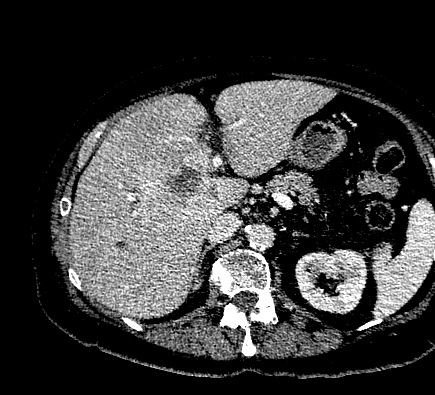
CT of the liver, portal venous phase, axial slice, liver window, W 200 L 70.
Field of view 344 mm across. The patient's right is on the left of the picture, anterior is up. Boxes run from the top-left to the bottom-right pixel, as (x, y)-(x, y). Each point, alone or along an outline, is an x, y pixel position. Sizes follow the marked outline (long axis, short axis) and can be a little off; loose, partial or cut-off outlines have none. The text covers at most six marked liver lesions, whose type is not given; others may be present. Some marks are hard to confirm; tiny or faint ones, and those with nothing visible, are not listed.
On this image: There is a round hypoattenuating, poorly enhancing focal lesion in the liver. This slice passes near its lower end. It is hypoattenuating to the liver parenchyma by about 50 HU (50 versus 100 HU). It lies at (185, 184).
Conclusion: Round hypoattenuating, poorly enhancing focal lesion in the liver on this slice.